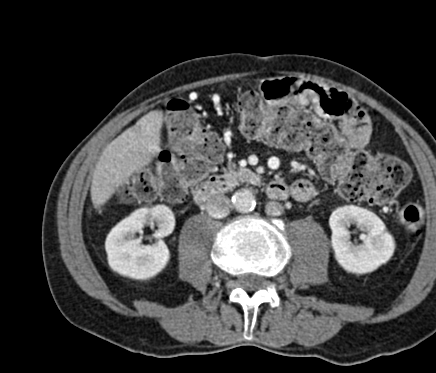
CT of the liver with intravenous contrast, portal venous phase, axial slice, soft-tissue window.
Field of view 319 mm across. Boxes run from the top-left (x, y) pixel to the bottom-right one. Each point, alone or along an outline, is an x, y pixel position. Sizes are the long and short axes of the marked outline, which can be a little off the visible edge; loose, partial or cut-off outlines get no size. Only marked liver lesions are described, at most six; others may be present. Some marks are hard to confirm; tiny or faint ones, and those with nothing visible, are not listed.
There is a hypoattenuating lesion in the right hepatic lobe, subcapsular, measuring about 5 mm. It is too small to characterize. Its bounding box is (135, 125) to (140, 130).